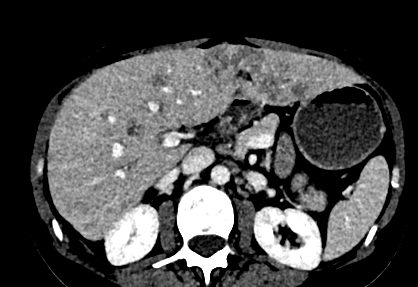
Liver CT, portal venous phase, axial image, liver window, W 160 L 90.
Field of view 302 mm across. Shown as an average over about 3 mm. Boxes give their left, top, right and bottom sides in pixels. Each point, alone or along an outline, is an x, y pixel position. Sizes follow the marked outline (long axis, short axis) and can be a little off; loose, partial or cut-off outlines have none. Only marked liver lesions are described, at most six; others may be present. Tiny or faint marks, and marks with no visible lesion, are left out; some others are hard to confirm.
On this image: Five focal liver lesions are marked on this slice. (1) Lobulated hypoattenuating lesion, in the left lobe, subcapsular, at (218, 61). (2) Hypoattenuating focal lesion in the left lobe, at (270, 84). (3) 11 by 11 mm hypoattenuating lesion in the liver, within left=127, top=121, right=141, bottom=135. (4) 12 by 9 mm hypoattenuating focal lesion in the liver, within left=152, top=74, right=166, bottom=85. (5) Hypoattenuating lesion, 11 by 9 mm, in the left liver lobe, within left=292, top=84, right=306, bottom=96. Lesion 1 measures about 80 HU against about 100 HU in the liver around it. It may consist of adjoining lesions.
Conclusion: Five liver lesions on this slice. All are hypoattenuating to the liver.